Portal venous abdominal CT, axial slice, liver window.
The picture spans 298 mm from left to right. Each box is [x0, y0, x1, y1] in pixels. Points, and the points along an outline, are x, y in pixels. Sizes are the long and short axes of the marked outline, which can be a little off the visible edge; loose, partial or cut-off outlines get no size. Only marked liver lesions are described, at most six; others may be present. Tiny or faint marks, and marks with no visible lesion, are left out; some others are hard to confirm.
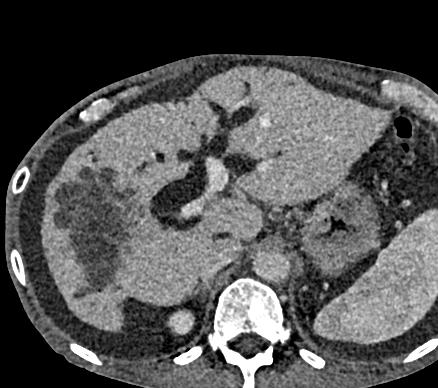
Large hypoattenuating mass lesion in the right hepatic lobe. It measures about 45 HU against about 95 HU in the liver around it. It enhances only in part, measuring from about 25 to 80 HU. Location on the image: (101, 219).